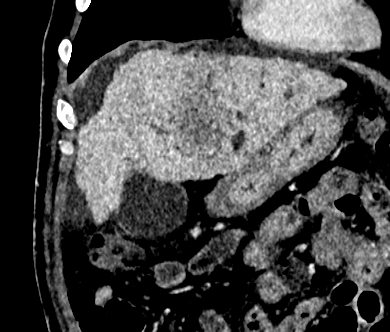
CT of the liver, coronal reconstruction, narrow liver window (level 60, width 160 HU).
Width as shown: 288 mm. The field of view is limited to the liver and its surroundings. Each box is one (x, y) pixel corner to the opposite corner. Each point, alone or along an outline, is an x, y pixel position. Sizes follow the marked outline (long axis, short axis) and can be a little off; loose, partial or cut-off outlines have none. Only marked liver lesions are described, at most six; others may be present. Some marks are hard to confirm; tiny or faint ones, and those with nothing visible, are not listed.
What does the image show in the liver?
This plane shows a large hypoattenuating mass in the left hepatic lobe.
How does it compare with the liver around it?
It measures about 65 HU against about 85 HU in the liver around it.
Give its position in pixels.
Location on the image: (205, 120).